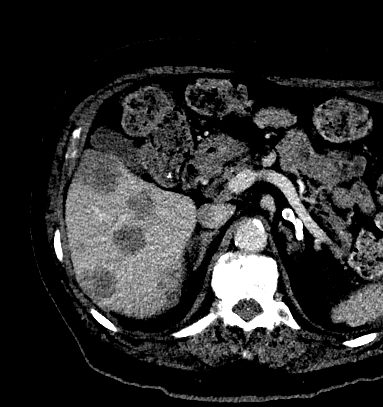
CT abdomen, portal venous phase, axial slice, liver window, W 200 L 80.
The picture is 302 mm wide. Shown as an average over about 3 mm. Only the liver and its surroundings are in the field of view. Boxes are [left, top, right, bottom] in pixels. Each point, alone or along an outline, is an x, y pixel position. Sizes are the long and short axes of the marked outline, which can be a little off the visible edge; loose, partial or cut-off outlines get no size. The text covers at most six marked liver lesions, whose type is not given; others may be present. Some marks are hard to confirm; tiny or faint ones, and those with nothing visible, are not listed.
There are five marked areas on this slice; they are parts of three liver lesions. (1) 38 by 34 mm round poorly enhancing, hypoattenuating mass lesion in the right liver lobe, within [75, 151, 121, 193]. (2) Poorly enhancing, hypoattenuating lesion, 31 by 26 mm, in the right liver lobe, posteriorly, within [79, 268, 116, 300]. (3a) Round hypoattenuating, poorly enhancing part in the right liver lobe, at (129, 240). It is larger on the slices above. (3b) Rounded hypoattenuating part in the right hepatic lobe, at (141, 205). This slice passes near its lower end. (3c) Hypoattenuating part in the right lobe, posteriorly, subcapsular, at (171, 295). It is larger on the slices above. Lesion 1 is hypoattenuating to the liver parenchyma by about 40 HU (55 versus 95 HU).